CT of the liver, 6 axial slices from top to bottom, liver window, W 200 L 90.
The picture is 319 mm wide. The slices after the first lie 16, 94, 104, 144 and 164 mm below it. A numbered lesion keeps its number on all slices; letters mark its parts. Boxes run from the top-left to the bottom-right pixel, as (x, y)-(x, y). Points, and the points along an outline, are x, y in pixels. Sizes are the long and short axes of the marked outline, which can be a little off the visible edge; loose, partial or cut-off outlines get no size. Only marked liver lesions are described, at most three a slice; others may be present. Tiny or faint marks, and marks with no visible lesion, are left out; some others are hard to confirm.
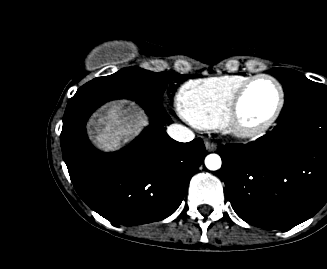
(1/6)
This slice shows two marked areas that join into one lesion outside it. (1a) Hypoattenuating part in the right liver lobe, at (99, 125). It is larger on the slices below. (1b) Hypoattenuating part, in the right hepatic lobe, at (127, 109). It is larger on the slices below. Part 1a is hypoattenuating to the liver parenchyma by about 20 HU (75 versus 95 HU).
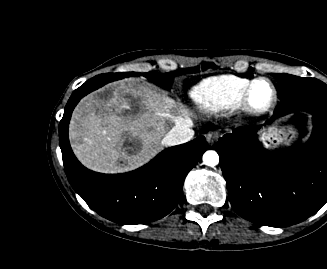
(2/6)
This slice shows five marked areas, which belong to three liver lesions. (1a) Hypoattenuating part, mainly in the right lobe, at (126, 100). (1b) 26 x 23 mm rounded hypoattenuating part in the right hepatic lobe, within (119, 131)-(142, 156). (1c) Rounded hypoattenuating part, 13 x 11 mm, in the right liver lobe, within (116, 157)-(128, 167). Part 1a is hypoattenuating to the liver parenchyma by about 20 HU (80 versus 100 HU).
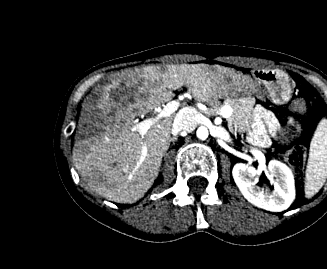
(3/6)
This slice shows at least five marked areas, which belong to at least four liver lesions. (1a) Large lobulated hypoattenuating part, mostly in the right hepatic lobe, at (99, 120). (1b) Lobulated hypoattenuating part, in the right liver lobe, posteriorly, at (96, 176). (2) Hypoattenuating lesion, in the right lobe, at (115, 164). Part 1a is hypoattenuating to the liver parenchyma by about 30 HU (75 versus 105 HU). Its outline is notched, as when neighboring lesions touch.
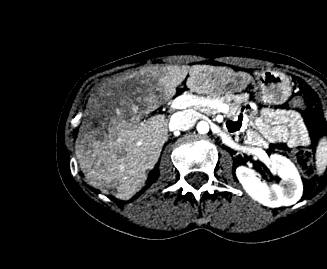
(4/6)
This slice shows at least three marked areas, which belong to at least two liver lesions. (1a) 103 x 49 mm hypoattenuating part mostly in the right hepatic lobe, outline (144, 74) (158, 79) (165, 90) (165, 99) (147, 111) (137, 113) (134, 117) (134, 122) (122, 130) (115, 141) (95, 141) (93, 143) (94, 149) (92, 154) (86, 155) (80, 146) (81, 135) (79, 130) (97, 88) (109, 81) (118, 82). (3) 11 x 9 mm round hypoattenuating lesion in the right lobe, within (116, 148)-(126, 157). (1b) Hypoattenuating part, in the right hepatic lobe, posteriorly, at (114, 184). Part 1a measures about 65 HU against about 105 HU in the liver around it.
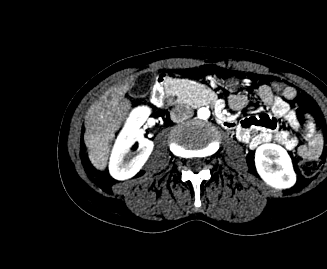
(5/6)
(1) Hypoattenuating lesion in the right liver lobe, toward the front. It is larger on the slices above. Position: (109, 97).
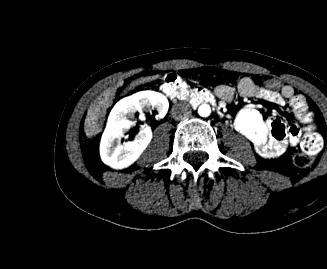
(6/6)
(4) This slice shows a hypoattenuating focal lesion in the right hepatic lobe. It is larger on the slices above. Location on the image: (102, 115).
Summary: The scan holds more than 15 marked liver lesions in both lobes.